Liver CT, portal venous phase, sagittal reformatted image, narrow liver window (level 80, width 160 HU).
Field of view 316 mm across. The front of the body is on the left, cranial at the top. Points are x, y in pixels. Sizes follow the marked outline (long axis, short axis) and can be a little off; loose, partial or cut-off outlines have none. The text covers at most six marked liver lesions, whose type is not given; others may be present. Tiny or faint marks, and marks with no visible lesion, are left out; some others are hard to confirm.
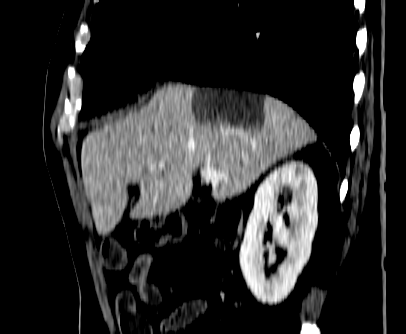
Description: This plane shows an oval hypoattenuating lesion in the right liver lobe, about 60 x 34 mm. It measures about 30 HU against about 90 HU in the liver around it. Its margin is well defined.
Impression: Oval hypoattenuating lesion, 6.0 cm, in the right liver lobe.